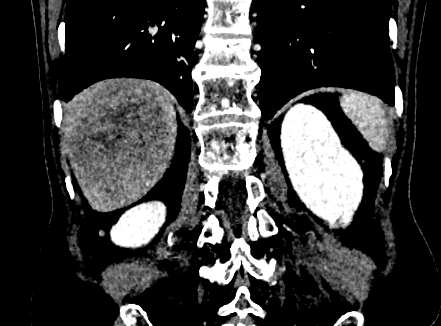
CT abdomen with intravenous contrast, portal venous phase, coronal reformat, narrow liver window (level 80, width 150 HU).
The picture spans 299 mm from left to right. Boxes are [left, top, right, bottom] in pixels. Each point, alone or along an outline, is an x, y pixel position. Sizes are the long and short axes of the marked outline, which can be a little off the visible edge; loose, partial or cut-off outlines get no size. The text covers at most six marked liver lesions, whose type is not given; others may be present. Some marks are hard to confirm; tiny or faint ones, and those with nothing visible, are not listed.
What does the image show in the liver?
There is a large hypoattenuating lesion in the right liver lobe.
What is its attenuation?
It is hypoattenuating to the liver parenchyma by about 20 HU (60 versus 80 HU). Its outline is notched, as when neighboring lesions touch.
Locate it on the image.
Location on the image: (135, 127).